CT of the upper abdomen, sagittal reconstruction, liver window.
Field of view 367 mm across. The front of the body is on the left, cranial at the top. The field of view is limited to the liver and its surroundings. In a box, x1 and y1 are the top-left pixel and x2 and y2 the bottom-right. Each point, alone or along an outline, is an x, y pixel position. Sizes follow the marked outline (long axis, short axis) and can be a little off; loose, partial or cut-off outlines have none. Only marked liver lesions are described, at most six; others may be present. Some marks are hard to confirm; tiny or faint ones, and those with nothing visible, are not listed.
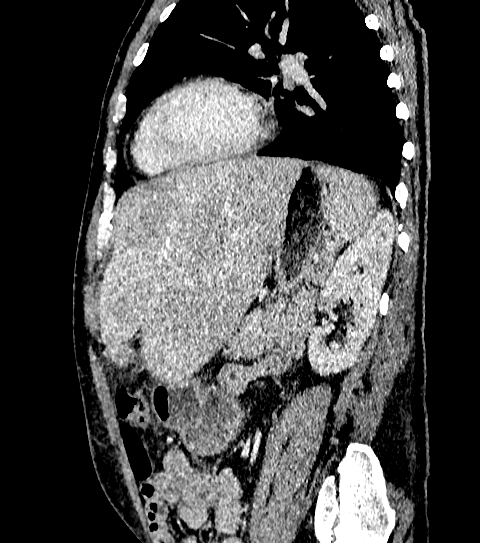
Description: At least four marked liver lesions are seen on this plane. (1) Slightly hypoattenuating lesion in the left lobe, at (205, 230). (2) Lesion, in the left liver lobe, at (150, 233). (3) Slightly hypoattenuating lesion in the left hepatic lobe, at (125, 314). (4) Hypoattenuating lesion, in the left liver lobe, at (268, 247). Lesion 1 is hypoattenuating to the liver parenchyma by about 15 HU (65 versus 80 HU).
Impression: Multiple liver lesions in the left lobe.